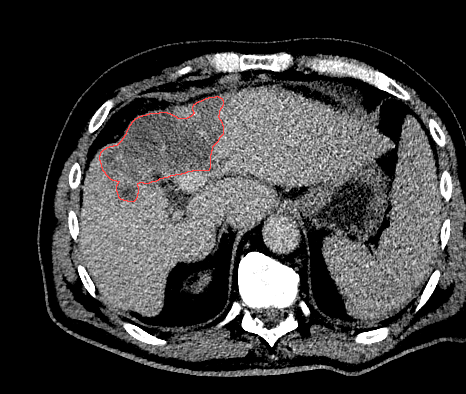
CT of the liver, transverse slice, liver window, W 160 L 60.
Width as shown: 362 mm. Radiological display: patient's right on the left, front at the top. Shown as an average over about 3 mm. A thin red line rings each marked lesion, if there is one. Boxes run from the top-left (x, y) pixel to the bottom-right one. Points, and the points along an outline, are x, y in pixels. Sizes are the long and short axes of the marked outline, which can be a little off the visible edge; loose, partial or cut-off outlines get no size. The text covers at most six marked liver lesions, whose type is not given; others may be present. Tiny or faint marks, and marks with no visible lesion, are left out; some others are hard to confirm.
This slice shows a lobulated hypoattenuating mass mostly in the right hepatic lobe, about 11.0 x 6.0 cm overall. Its attenuation is about 45 HU; the adjacent liver is about 70 HU. It may consist of adjoining lesions.